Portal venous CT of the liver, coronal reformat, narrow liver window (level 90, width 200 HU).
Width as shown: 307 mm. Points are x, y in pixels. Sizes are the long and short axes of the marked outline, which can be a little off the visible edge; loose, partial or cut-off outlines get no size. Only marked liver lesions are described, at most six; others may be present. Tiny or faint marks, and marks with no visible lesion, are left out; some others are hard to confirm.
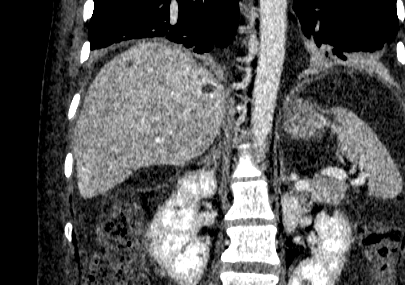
Findings: Two focal liver lesions are marked on this plane. (1) 1.0 x 0.9 cm round poorly enhancing, hypoattenuating lesion in the liver, at (207, 88). (2) 0.6 cm hypoattenuating lesion in the right liver lobe, at (129, 63). Lesion 2 is too small to characterize. Lesion 1's attenuation is about 45 HU; the adjacent liver is about 110 HU. Its margin is well defined.
Conclusion: Multiple liver lesions, up to 1.0 cm here.